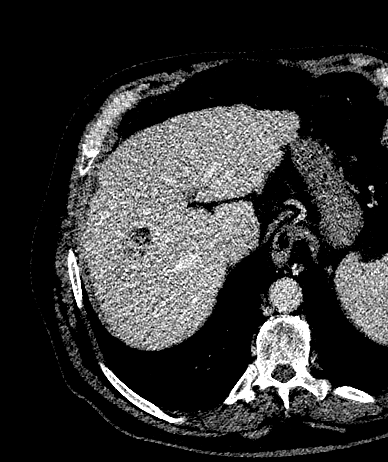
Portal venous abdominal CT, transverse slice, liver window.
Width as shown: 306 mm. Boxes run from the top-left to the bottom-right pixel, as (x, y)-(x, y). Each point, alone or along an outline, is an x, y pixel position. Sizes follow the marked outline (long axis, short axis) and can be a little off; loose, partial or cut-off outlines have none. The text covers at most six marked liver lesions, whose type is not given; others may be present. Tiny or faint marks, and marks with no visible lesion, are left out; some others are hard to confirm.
Findings: Two marked liver lesions are seen on this slice. (1) Hypoattenuating, poorly enhancing lesion, 18 x 16 mm, in the right hepatic lobe, outline (144, 227) (147, 228) (149, 231) (150, 242) (144, 245) (138, 245) (131, 241) (129, 233) (135, 228) (139, 229). (2) Hypoattenuating lesion in the right liver lobe, at (142, 252). Lesion 1 measures about 35 HU against about 85 HU in the liver around it.
IMPRESSION: Two liver lesions in the right lobe, the largest 1.8 cm on this slice.